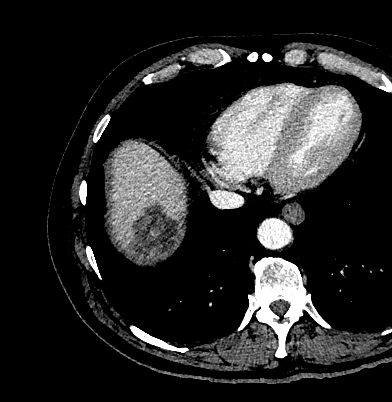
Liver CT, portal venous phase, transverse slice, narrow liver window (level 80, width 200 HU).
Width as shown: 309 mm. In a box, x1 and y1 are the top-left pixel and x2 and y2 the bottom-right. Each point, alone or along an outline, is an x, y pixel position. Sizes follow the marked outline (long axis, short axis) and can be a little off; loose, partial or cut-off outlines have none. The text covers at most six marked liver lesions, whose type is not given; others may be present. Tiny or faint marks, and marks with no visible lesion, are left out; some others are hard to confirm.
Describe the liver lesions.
Hypoattenuating, poorly enhancing lesion in the right liver lobe, about 46 x 38 mm.
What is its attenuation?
Its attenuation is about 40 HU; the adjacent liver is about 100 HU.
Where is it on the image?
Position: x1=129 y1=204 x2=179 y2=259.